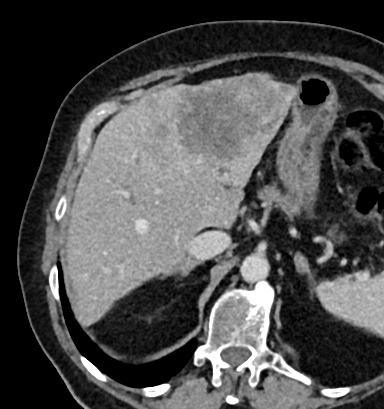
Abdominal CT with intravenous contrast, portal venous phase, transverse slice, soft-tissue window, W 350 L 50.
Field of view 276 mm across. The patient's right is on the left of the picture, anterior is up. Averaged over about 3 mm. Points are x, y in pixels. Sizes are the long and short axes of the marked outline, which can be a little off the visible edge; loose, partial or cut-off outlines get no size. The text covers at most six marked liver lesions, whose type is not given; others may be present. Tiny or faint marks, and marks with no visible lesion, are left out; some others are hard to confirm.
Findings: One marked liver lesion appears as two separate parts on this slice. (1a) 84 by 59 mm hypoattenuating part in the left hepatic lobe, abutting the liver capsule, at (216, 120). (1b) 8 mm hypoattenuating part in the liver, at (162, 131). Part 1a measures about 60 HU against about 100 HU in the liver around it. It is partially enhancing, ranging from about 35 to 90 HU.